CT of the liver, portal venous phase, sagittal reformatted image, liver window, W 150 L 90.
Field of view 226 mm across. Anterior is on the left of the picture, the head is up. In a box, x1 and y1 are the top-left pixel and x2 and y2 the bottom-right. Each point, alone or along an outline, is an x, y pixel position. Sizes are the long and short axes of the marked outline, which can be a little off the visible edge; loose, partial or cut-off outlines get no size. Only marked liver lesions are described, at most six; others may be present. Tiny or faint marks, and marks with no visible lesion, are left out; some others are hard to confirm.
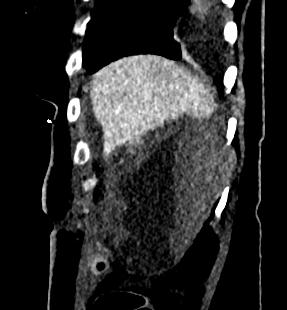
{"findings": "This plane shows a large hypoattenuating lesion in the right liver lobe, abutting the liver capsule.", "appearance": "It is hypoattenuating to the liver parenchyma by about 75 HU (45 versus 120 HU). Its attenuation is heterogeneous, from about 15 to 75 HU. It contains markedly hyperattenuating material (over 500 HU) at (228, 132).", "position": "It lies at (164, 188).", "impression": "Large hypoattenuating lesion in the right liver lobe on this plane."}